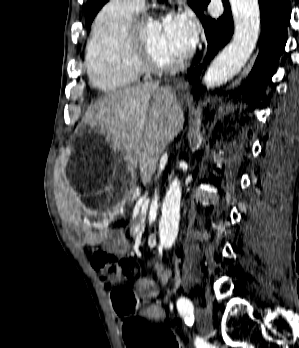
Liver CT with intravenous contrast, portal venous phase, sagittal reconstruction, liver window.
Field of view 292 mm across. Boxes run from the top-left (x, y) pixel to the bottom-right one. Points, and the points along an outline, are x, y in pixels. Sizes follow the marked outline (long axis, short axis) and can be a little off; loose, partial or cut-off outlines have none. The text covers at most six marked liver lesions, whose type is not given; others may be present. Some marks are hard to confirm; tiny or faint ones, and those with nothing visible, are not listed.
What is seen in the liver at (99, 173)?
Hypoattenuating, poorly enhancing mass lesion in the left hepatic lobe, about 88 by 60 mm. Its attenuation is about 35 HU; the adjacent liver is about 95 HU.
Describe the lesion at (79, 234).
Mildly hypoattenuating lesion in the left hepatic lobe. Its attenuation is about 70 HU; the adjacent liver is about 85 HU.